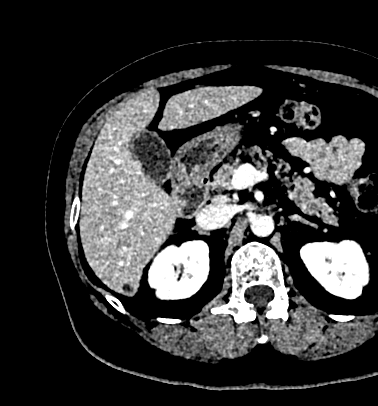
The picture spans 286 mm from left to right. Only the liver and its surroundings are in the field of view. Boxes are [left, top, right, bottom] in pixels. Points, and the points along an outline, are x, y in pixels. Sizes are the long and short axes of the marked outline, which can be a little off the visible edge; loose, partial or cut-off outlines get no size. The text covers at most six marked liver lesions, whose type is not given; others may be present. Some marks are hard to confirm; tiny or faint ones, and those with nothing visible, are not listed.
Liver CT, portal venous phase, axial slice, liver window.
This slice shows a hypoattenuating lesion in the right lobe, toward the back, subcapsular, about 9 x 7 mm. It lies within [123, 284, 133, 293].